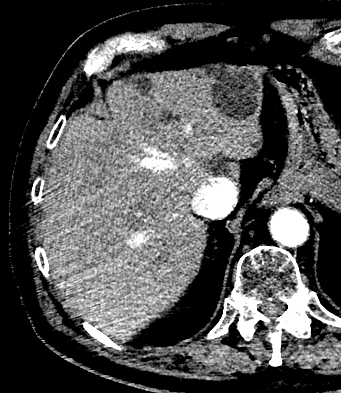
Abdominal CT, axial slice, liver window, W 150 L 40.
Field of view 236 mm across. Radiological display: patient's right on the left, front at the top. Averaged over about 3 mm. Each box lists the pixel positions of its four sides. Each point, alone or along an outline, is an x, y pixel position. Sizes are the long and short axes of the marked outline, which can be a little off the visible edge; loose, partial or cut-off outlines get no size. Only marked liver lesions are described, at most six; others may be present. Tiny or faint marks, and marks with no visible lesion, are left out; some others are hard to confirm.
FINDINGS: There are four marked areas on this slice; they are parts of three liver lesions. (1a) 38 by 34 mm round hypoattenuating part mostly in the left hepatic lobe, outline (222, 68) (247, 71) (256, 81) (258, 86) (257, 106) (255, 110) (247, 116) (229, 116) (220, 112) (213, 105) (212, 90) (216, 81) (216, 73). (2) Ovoid hypoattenuating focal lesion, 17 by 12 mm, in the liver, outline (216, 157) (229, 160) (230, 166) (225, 173) (214, 174) (207, 169) (207, 161). (3) 17 by 12 mm ovoid hypoattenuating lesion in the liver, outline (136, 77) (146, 77) (150, 80) (152, 86) (147, 94) (141, 93) (133, 83) (128, 81) (129, 79). (1b) Hypoattenuating part, in the liver, at (168, 116). Part 1a is hypoattenuating to the liver parenchyma by about 35 HU (10 versus 45 HU).
Summary: Multiple liver lesions, up to 3.8 cm here. All are hypoattenuating to the liver.